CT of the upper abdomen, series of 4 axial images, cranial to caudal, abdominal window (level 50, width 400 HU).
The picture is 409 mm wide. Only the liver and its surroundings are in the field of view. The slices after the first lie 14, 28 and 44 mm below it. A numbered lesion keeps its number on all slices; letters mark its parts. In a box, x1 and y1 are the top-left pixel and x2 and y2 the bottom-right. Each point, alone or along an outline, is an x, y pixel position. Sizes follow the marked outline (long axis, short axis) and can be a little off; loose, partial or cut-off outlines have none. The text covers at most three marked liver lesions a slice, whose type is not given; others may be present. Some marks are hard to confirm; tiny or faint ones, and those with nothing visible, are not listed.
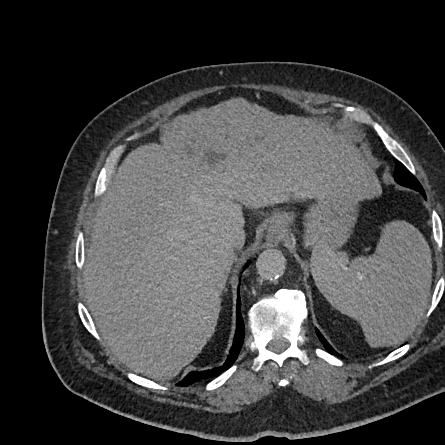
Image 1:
(1) There is a focal lesion in the liver, measuring about 22 by 17 mm. Its bounding box is x1=202 y1=150 x2=224 y2=167.
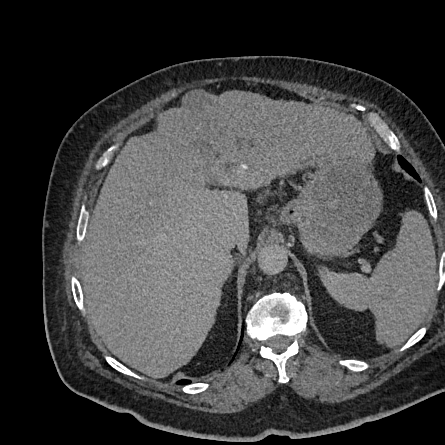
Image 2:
(2) This slice shows a focal lesion in the liver, abutting the liver capsule, about 21 by 18 mm. It lies within x1=185 y1=92 x2=207 y2=111.
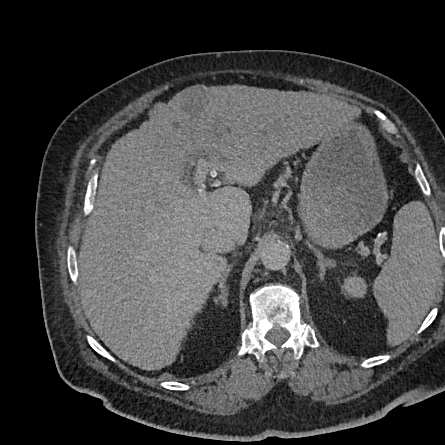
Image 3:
This slice shows two marked liver lesions. (2) Rounded lesion, 29 by 26 mm, in the liver, subcapsular, within x1=180 y1=87 x2=208 y2=116. (3) 6 mm focal lesion in the liver, within x1=173 y1=122 x2=179 y2=127. Lesion 3 is too small to characterize.
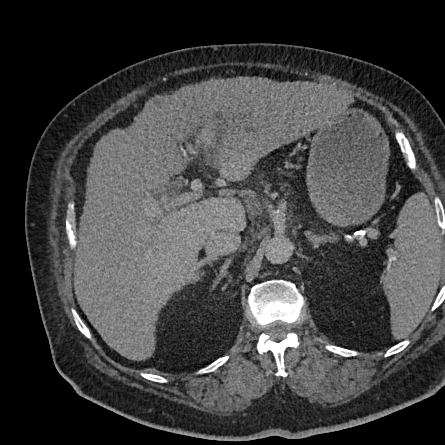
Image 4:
(4) This slice shows a lesion in the left hepatic lobe. Position: (216, 120).
Conclusion: These slices show four marked liver lesions. The largest has a longest axial diameter of 29 mm over all slices, spans 33 mm from top to bottom and holds about 12 mL.